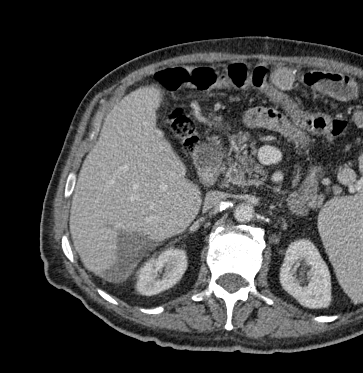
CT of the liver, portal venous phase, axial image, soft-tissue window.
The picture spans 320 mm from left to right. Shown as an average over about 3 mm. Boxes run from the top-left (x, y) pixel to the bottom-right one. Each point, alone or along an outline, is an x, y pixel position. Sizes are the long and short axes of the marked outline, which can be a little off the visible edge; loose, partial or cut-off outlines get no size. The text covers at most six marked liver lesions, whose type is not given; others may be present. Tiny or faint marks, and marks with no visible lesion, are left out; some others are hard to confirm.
FINDINGS: Hypoattenuating lesion in the right hepatic lobe, toward the back, subcapsular. It is hypoattenuating to the liver parenchyma by about 65 HU (30 versus 95 HU). It is well circumscribed. Location on the image: (131, 245).
Summary: Hypoattenuating lesion in the right hepatic lobe.